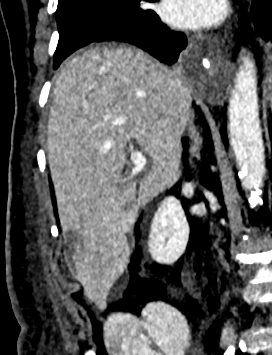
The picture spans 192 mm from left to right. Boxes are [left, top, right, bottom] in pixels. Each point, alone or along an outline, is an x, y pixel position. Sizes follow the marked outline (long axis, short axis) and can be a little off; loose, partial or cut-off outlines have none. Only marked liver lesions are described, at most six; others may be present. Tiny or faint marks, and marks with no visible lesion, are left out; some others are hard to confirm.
CT abdomen, portal venous phase, coronal reformat, liver window, W 200 L 80.
{"findings": "Poorly enhancing, hypoattenuating focal lesion in the right lobe, about 29 by 14 mm overall.", "appearance": "Its attenuation is about 60 HU; the adjacent liver is about 100 HU. Its outline is notched, as when neighboring lesions touch.", "position": "[65, 228, 83, 267].", "impression": "Poorly enhancing, hypoattenuating focal lesion in the right lobe, up to 2.9 cm here."}